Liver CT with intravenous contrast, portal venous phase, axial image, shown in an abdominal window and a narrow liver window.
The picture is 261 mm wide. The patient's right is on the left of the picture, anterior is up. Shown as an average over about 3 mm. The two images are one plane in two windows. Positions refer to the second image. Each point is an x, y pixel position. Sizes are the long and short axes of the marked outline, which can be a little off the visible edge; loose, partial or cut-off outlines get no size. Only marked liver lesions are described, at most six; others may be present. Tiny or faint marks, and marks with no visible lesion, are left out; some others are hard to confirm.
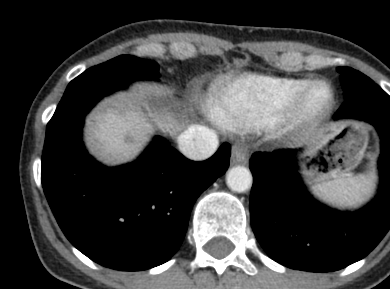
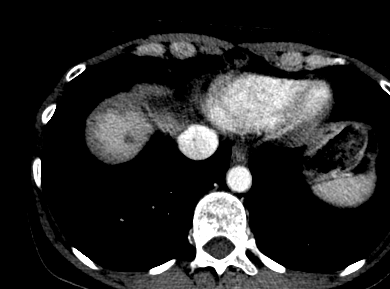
On this image: This slice shows a hypoattenuating lesion in the right liver lobe, about 6 mm. It lies at (128, 139).
IMPRESSION: Hypoattenuating lesion, 6 mm, in the right liver lobe.